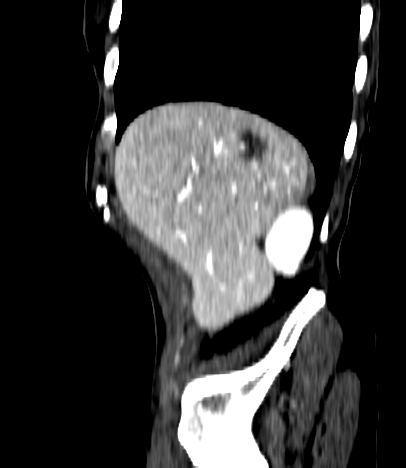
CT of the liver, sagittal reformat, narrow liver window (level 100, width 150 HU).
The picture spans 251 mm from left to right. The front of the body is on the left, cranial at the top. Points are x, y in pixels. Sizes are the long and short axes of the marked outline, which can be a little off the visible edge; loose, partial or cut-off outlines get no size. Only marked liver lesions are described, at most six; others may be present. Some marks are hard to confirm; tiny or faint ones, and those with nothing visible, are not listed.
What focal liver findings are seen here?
A hypoattenuating lesion is seen in the right hepatic lobe, toward the back; it measures about 2.2 x 1.6 cm on this plane.
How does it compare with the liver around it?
It is hypoattenuating to the liver parenchyma by about 65 HU (55 versus 120 HU).